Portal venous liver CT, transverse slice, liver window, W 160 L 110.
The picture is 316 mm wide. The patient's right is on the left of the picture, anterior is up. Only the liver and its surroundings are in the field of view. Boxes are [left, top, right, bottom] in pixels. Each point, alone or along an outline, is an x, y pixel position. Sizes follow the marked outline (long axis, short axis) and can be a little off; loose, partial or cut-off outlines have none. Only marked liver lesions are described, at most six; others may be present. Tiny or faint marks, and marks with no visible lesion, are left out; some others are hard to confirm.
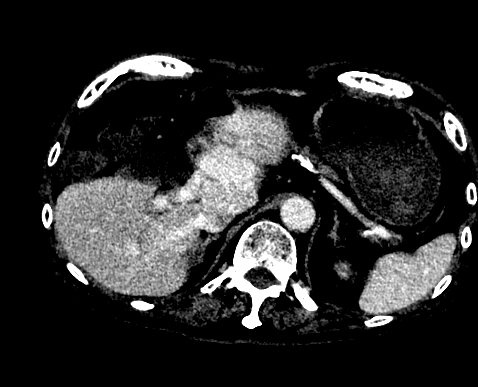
Description: Hyperattenuating mass lesion in the liver. It is larger on the slices above. It is hyperattenuating to the liver parenchyma by about 30 HU (155 versus 125 HU). It lies at (224, 182).
Conclusion: Hyperattenuating mass lesion in the liver.